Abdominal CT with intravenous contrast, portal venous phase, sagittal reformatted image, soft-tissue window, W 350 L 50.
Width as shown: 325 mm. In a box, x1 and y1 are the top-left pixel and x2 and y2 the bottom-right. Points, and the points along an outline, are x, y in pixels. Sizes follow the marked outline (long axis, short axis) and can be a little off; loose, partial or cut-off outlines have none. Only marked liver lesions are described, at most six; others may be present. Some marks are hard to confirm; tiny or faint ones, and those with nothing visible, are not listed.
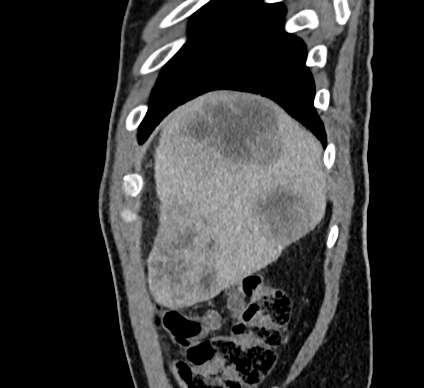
FINDINGS: There are four marked areas on this plane; they are parts of two liver lesions. (1a) 81 x 55 mm hypoattenuating part in the right lobe, outline 214,97 248,97 249,101 270,103 277,114 278,134 282,144 277,161 267,166 255,162 239,162 228,166 219,154 203,144 183,139 180,135 181,121 187,116 198,114 205,101 213,101. (1b) Large lobulated hypoattenuating part in the right hepatic lobe, at (182, 259). (2) Round hypoattenuating, poorly enhancing lesion, 47 x 46 mm, in the right hepatic lobe, toward the back, outline 277,184 286,184 296,189 297,191 302,192 311,202 313,208 313,220 309,228 298,237 283,243 271,241 267,238 262,233 260,223 253,213 253,208 259,193 263,189 273,187. (1c) Hypoattenuating part, in the right liver lobe, at (205, 221). Part 1a is hypoattenuating to the liver parenchyma by about 55 HU (30 versus 85 HU). It enhances only in part, measuring from about 5 to 65 HU.
Impression: Multiple liver lesions in the right lobe. All are hypoattenuating to the liver.